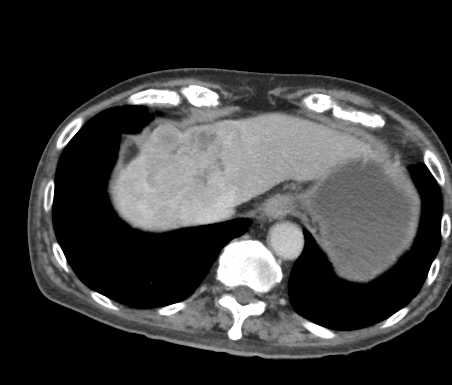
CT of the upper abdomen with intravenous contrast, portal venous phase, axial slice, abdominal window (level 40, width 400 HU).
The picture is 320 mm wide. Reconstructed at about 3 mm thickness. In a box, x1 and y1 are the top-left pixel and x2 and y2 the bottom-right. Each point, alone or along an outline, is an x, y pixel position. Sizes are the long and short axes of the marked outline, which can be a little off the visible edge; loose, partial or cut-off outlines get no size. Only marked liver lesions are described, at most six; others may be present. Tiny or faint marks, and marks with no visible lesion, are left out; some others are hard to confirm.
{"findings": "Large lesion with heterogeneous contrast enhancement in the liver.", "appearance": "Its values run from about 70 to 130 HU.", "position": "(181, 174).", "impression": "Large lesion with heterogeneous contrast enhancement in the liver."}